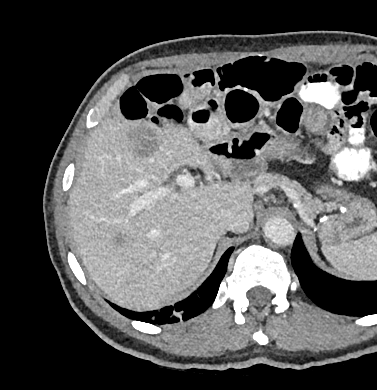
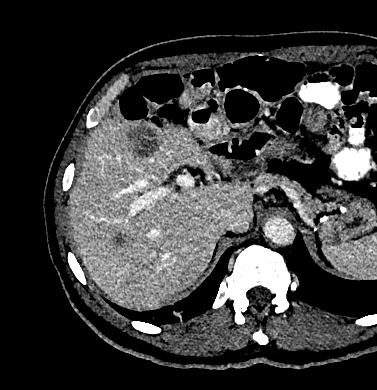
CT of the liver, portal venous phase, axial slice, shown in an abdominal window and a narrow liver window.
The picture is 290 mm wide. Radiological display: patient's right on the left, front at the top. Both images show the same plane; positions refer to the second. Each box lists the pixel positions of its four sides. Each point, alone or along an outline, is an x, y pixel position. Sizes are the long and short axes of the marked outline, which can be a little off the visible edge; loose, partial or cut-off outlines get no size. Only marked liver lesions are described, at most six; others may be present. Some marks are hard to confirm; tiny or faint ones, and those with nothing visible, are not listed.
Description: This slice shows two marked liver lesions. (1) Round hypoattenuating focal lesion mainly in the right lobe, at (144, 139). This slice passes near its lower end. (2) 12 x 11 mm rounded hypoattenuating focal lesion in the right lobe, outline (117, 233) (121, 233) (125, 236) (125, 243) (123, 246) (115, 246) (112, 242) (113, 237). Lesion 1's attenuation is about 70 HU; the adjacent liver is about 115 HU.
Summary: Two liver lesions in the right lobe on this slice.